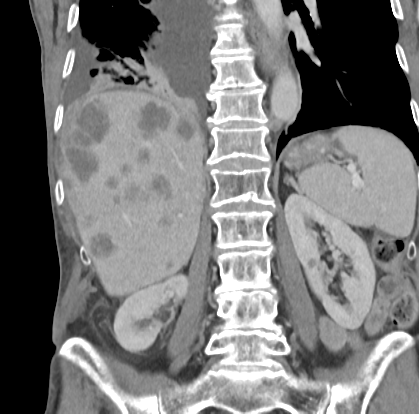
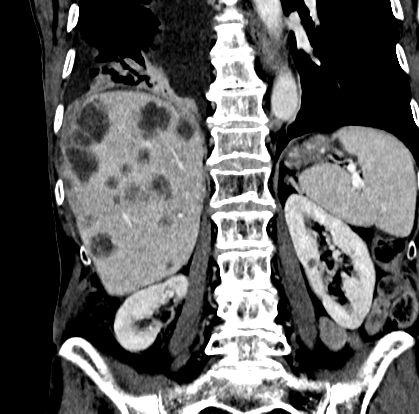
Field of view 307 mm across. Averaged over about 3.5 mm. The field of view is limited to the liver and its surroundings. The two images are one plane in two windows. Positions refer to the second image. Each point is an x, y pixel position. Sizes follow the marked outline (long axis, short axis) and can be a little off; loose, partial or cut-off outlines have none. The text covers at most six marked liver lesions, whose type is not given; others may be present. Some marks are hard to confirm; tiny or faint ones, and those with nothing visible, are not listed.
Portal venous CT of the liver, coronal reformat, soft-tissue window, then liver window.
- Findings: There are at least ten marked areas on this plane; they are parts of at least four liver lesions. (1a) Large hypoattenuating, poorly enhancing part in the right hepatic lobe, at (85, 132). (1b) Lobulated hypoattenuating part mainly in the right lobe, 46 by 28 mm overall, at (152, 119). (1c) Lobulated hypoattenuating part, in the right hepatic lobe, at (158, 187). (2) 20 by 20 mm hypoattenuating, poorly enhancing lesion in the right lobe, at (101, 245). (1d) 9 mm hypoattenuating part in the right hepatic lobe, at (143, 156). (1e) Hypoattenuating part, 9 mm, in the right liver lobe, at (112, 183).
- Appearance: Part 1a's attenuation is about 40 HU; the adjacent liver is about 100 HU. It could be a cluster of lesions or two adjacent lesions that have merged.
- Impression: Multiple liver lesions in the right lobe. All are hypoattenuating to the liver.